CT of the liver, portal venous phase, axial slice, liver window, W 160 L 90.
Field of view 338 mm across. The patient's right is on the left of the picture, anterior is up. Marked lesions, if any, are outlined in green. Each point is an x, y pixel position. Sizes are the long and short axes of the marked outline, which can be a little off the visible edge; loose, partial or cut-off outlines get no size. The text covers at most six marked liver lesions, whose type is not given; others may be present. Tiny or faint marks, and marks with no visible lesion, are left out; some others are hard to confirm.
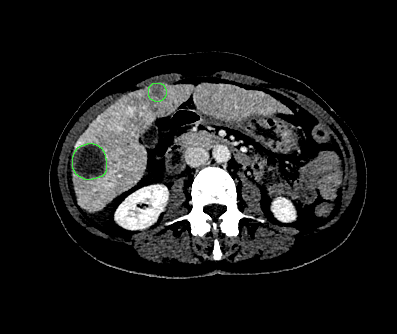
Description: This slice shows two marked liver lesions. (1) Rounded poorly enhancing, hypoattenuating lesion, 31 x 30 mm, in the right lobe, at (89, 161). (2) 15 x 15 mm hypoattenuating lesion in the liver, at (157, 92). Lesion 1 is hypoattenuating to the liver parenchyma by about 70 HU (35 versus 105 HU).
Summary: Multiple liver lesions, up to 3.1 cm here.